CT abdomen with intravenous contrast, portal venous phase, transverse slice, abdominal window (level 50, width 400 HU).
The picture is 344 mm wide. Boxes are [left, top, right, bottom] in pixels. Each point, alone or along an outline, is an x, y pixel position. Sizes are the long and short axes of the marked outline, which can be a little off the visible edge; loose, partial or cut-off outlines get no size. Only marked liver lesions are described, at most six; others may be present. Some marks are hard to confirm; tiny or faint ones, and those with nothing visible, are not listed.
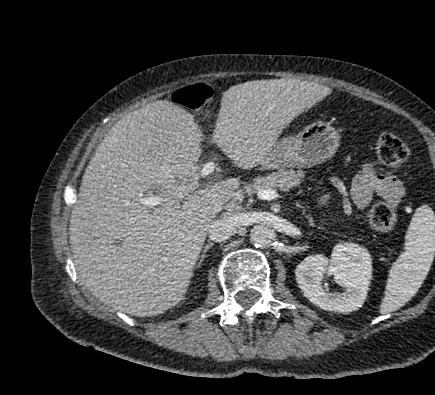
Description: Hypoattenuating lesion in the liver. It is larger on the slices above. Its attenuation is about 65 HU; the adjacent liver is about 95 HU. Position: (187, 180).
IMPRESSION: Hypoattenuating lesion in the liver.